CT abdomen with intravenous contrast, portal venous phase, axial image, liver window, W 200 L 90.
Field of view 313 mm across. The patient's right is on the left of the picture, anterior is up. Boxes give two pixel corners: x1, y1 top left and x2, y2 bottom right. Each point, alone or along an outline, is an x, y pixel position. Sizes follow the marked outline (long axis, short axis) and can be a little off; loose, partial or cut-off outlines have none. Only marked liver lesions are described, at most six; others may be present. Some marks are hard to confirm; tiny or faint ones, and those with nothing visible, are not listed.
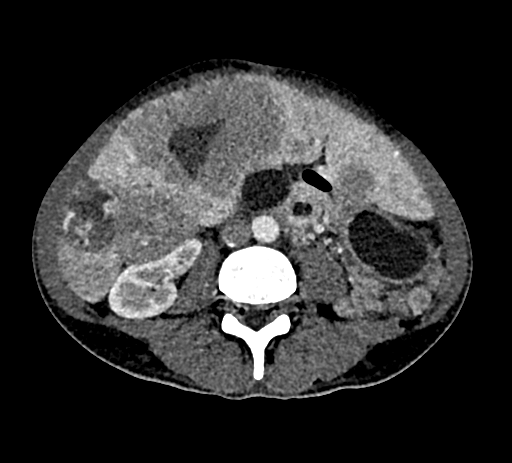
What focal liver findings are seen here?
There are at least four marked areas on this slice; they are parts of at least three liver lesions. (1a) Hypoattenuating part, 97 by 72 mm, in the liver, within x1=126 y1=78 x2=283 y2=196. (2) Ovoid hypoattenuating lesion, 79 by 43 mm, in the right lobe, within x1=67 y1=180 x2=194 y2=262. (3) Hypoattenuating lesion, mostly in the left hepatic lobe, at (358, 175). (1b) 7 mm hypoattenuating part in the left lobe, within x1=292 y1=143 x2=302 y2=153.
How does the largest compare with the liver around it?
Part 1a measures about 75 HU against about 110 HU in the liver around it. It is partially enhancing, ranging from about 30 to 95 HU.